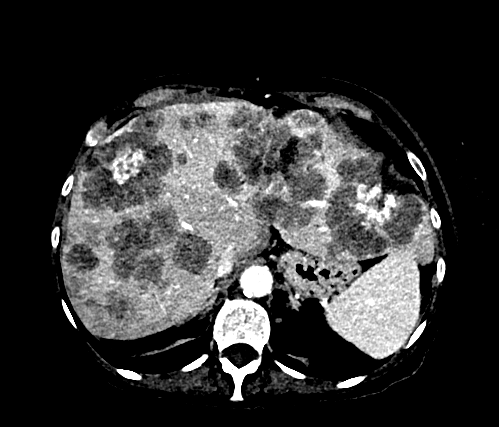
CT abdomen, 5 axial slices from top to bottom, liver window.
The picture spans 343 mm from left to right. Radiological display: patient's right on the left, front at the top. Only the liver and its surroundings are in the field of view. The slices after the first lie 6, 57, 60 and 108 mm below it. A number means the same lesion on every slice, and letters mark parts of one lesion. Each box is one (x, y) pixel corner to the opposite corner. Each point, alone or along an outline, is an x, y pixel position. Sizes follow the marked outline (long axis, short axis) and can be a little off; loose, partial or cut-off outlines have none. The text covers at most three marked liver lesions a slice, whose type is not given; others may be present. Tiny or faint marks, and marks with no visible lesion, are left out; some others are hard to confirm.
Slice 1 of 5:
There are seven marked areas on this slice; they are parts of three liver lesions. (1a) Large hypoattenuating part, mainly in the left lobe, at (271, 159). (1b) Hypoattenuating part, 11.8 x 7.3 cm overall, mainly in the right lobe, within (82, 116) to (211, 287). (2) 2.3 x 1.9 cm round hypoattenuating lesion in the right hepatic lobe, within (66, 243) to (98, 271). Part 1a measures about 95 HU against about 135 HU in the liver around it. It is heterogeneous, ranging from about 50 to 155 HU.
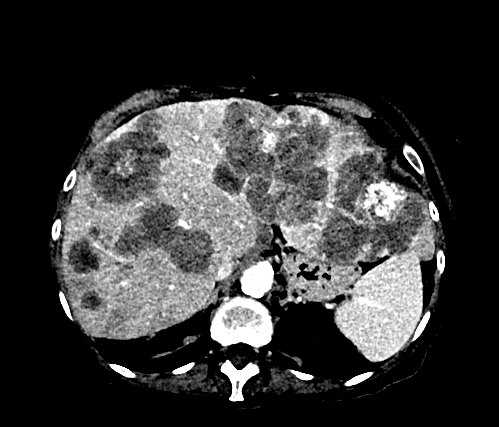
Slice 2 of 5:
There are at least six marked areas on this slice; they are parts of at least four liver lesions. (1a) Lobulated hypoattenuating part mainly in the left lobe, 10.1 x 7.8 cm overall, within (214, 100) to (329, 243). (1b) Hypoattenuating part in the liver, 11.6 x 6.9 cm overall, outline 147,116 157,118 157,139 169,152 162,164 153,197 171,206 182,226 208,235 212,261 202,272 180,269 161,249 119,254 115,249 116,240 136,222 146,201 113,204 91,195 84,170 86,153 134,130 139,120. (1c) Large heterogeneous part in the left lobe, at (376, 217). Part 1a is hypoattenuating to the liver parenchyma by about 45 HU (95 versus 140 HU). Its attenuation is heterogeneous, from about 70 to 145 HU.
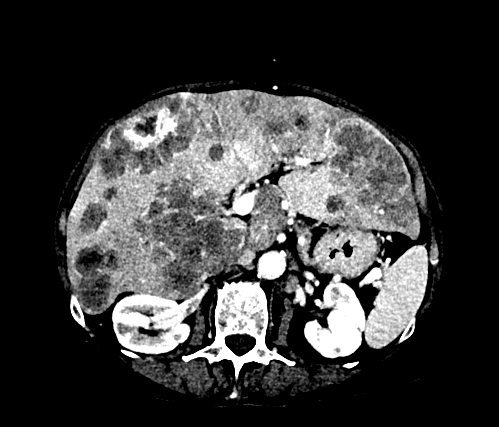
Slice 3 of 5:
There are 11 marked areas on this slice; they are parts of five liver lesions. (1a) Lobulated hypoattenuating part in the liver, 8.1 x 6.6 cm overall, within (133, 179) to (241, 295). (1b) Hypoattenuating part, 8.2 x 4.5 cm, in the left lobe, within (330, 125) to (415, 227). (1c) 8.0 x 4.0 cm heterogeneous part in the liver, within (99, 96) to (198, 178). Part 1a measures about 90 HU against about 135 HU in the liver around it. Its attenuation is heterogeneous, from about 65 to 125 HU.
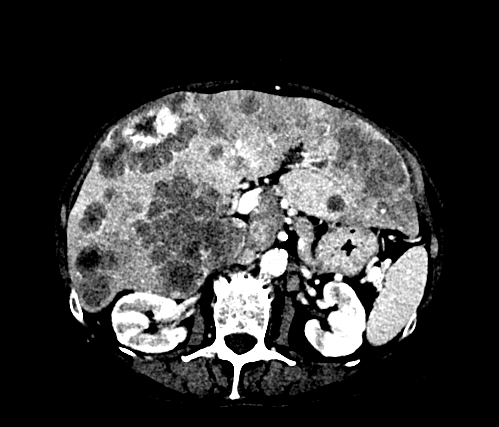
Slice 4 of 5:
There are at least 11 marked areas on this slice; they are parts of at least five liver lesions. (1a) 8.4 x 7.7 cm hypoattenuating part in the liver, within (133, 174) to (243, 295). (1b) Heterogeneous part, 7.9 x 4.2 cm, in the liver, within (98, 94) to (196, 178). (1c) Hypoattenuating part, 8.2 x 4.1 cm, in the left liver lobe, within (333, 126) to (413, 226). Part 1a is hypoattenuating to the liver parenchyma by about 50 HU (85 versus 135 HU). Its attenuation is heterogeneous, from about 60 to 120 HU.
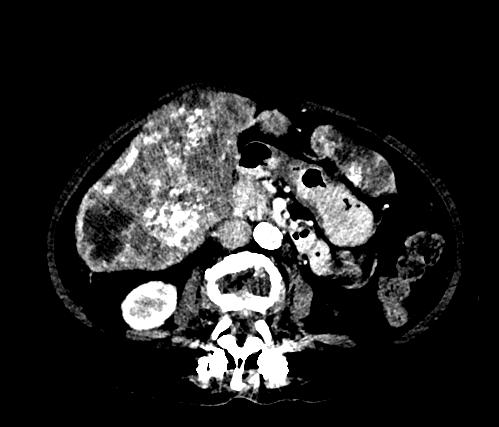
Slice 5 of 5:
This slice shows three marked areas that join into one lesion outside it. (1a) Large heterogeneous part, in the liver, subcapsular, at (143, 201). (1b) 5.5 x 2.8 cm hypoattenuating part in the left liver lobe, within (330, 130) to (392, 195). (1c) Hypoattenuating part in the left liver lobe, at (280, 124).
IMPRESSION: More than 15 liver lesions are marked in the scan in both lobes.